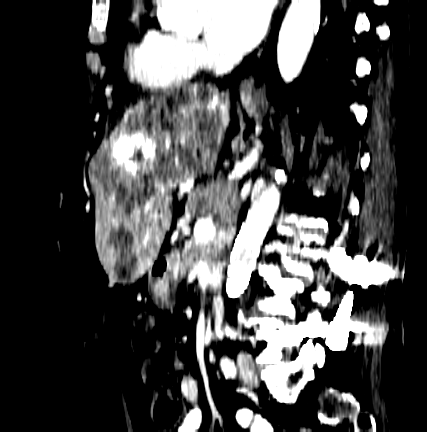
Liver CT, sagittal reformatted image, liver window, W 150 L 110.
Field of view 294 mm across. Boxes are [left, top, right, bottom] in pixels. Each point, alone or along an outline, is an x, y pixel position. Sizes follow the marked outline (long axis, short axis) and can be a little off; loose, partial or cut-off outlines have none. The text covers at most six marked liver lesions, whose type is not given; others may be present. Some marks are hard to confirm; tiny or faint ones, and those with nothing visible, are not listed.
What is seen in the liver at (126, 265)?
Lobulated hypoattenuating lesion in the left lobe, about 38 by 17 mm overall. It measures about 80 HU against about 130 HU in the liver around it. Its outline is notched, as when neighboring lesions touch.
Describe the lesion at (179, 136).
Heterogeneous mass lesion in the left liver lobe, about 106 by 70 mm.